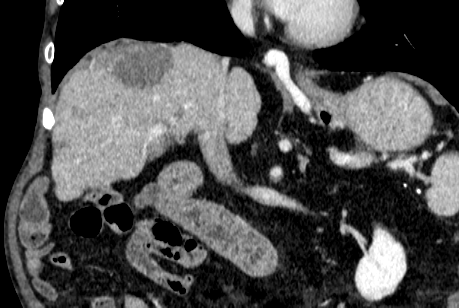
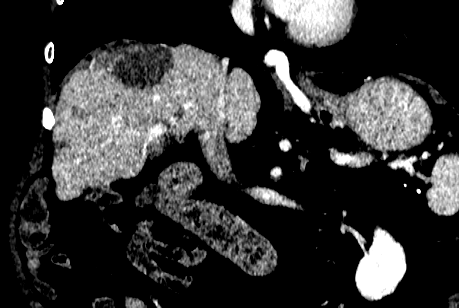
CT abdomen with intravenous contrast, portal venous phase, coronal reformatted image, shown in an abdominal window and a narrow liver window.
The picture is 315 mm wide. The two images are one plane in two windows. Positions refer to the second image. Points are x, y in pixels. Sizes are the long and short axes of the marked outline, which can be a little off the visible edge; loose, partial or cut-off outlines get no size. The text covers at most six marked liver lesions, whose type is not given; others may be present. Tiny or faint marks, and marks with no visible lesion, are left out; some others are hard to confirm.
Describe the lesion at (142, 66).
Poorly enhancing, hypoattenuating lesion in the right liver lobe, subcapsular, about 52 by 31 mm. Its attenuation is about 50 HU; the adjacent liver is about 115 HU.
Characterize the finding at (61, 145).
Hypoattenuating lesion in the right hepatic lobe.